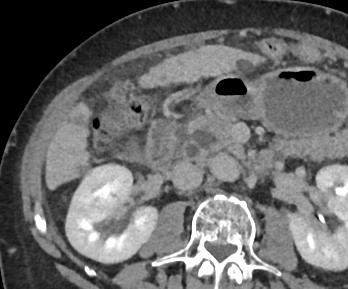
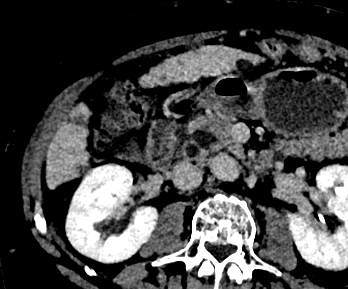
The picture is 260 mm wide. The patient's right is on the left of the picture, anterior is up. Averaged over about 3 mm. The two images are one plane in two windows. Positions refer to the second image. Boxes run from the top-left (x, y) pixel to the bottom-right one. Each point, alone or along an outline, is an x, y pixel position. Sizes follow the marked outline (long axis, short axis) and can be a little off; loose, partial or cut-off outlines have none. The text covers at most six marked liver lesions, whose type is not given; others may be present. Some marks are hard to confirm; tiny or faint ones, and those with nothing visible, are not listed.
Portal venous CT of the liver, transverse slice, shown in an abdominal window and a narrow liver window.
- Findings: An oval hypoattenuating focal lesion is seen in the left lobe; it measures about 12 x 9 mm on this slice.
- Appearance: It measures about 15 HU against about 90 HU in the liver around it.
- Position: Its outline runs through 237,59 249,60 251,66 246,70 240,70 236,67.
- Impression: Oval hypoattenuating focal lesion, 1.2 cm, in the left lobe.